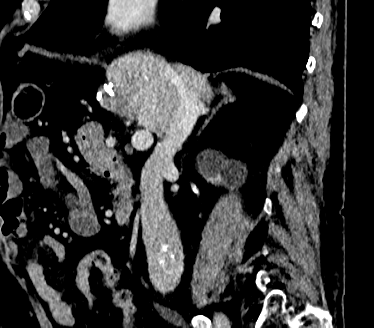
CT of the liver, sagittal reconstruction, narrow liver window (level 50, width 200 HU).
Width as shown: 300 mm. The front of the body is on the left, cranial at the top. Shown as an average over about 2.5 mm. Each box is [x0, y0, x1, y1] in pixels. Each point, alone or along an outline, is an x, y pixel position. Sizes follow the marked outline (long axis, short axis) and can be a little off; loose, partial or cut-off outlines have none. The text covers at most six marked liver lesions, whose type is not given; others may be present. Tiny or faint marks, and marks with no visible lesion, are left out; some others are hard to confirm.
- Findings: This plane shows a hypoattenuating lesion in the liver.
- Appearance: Its attenuation is about 60 HU; the adjacent liver is about 80 HU.
- Position: (123, 102).
- Impression: Hypoattenuating lesion in the liver.